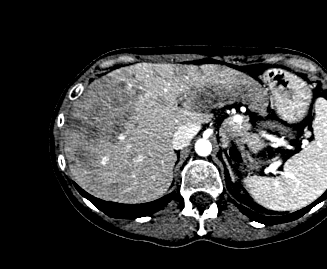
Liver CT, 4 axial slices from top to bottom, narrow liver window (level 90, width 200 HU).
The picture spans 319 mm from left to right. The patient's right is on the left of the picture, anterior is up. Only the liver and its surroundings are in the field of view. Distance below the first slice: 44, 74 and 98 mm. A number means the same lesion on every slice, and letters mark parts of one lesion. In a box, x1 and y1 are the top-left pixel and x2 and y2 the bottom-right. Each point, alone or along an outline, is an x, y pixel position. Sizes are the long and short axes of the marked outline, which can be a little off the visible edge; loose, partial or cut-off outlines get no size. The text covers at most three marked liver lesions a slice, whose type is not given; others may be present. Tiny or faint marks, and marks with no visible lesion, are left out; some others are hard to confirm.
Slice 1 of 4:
At least two marked liver lesions are seen on this slice. (1) Large lobulated hypoattenuating mass lesion in the right liver lobe, at (110, 109). (2) Large lobulated hypoattenuating lesion in the liver, at (203, 98). Lesion 1 measures about 80 HU against about 105 HU in the liver around it. It may consist of adjoining lesions.
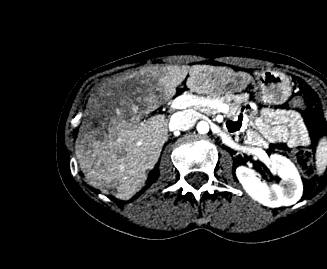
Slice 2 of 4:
There are at least three marked areas on this slice; they are parts of at least two liver lesions. (1a) 10.3 x 4.9 cm hypoattenuating part mainly in the right lobe, outline 144,74 158,79 165,90 165,99 147,111 137,113 134,117 134,122 122,130 115,141 95,141 93,143 94,149 92,154 86,155 80,146 81,135 79,130 97,88 109,81 118,82. (3) 1.1 x 0.9 cm hypoattenuating lesion in the right hepatic lobe, within x1=116 y1=148 x2=126 y2=157. (1b) Hypoattenuating part, in the right liver lobe, toward the back, at (114, 184). Part 1a measures about 65 HU against about 105 HU in the liver around it.
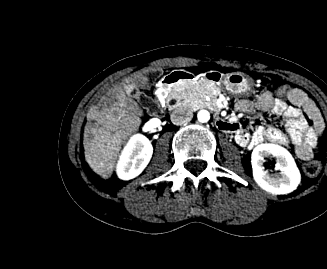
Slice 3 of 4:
At least two marked liver lesions are seen on this slice. (1) Hypoattenuating lesion in the right liver lobe, anteriorly, at (112, 99). This slice passes near its lower end. (4) 0.6 cm hypoattenuating lesion in the right liver lobe, within x1=87 y1=134 x2=92 y2=138. At this size, lesion 4 is too small to characterize. Lesion 1 is hypoattenuating to the liver parenchyma by about 20 HU (70 versus 90 HU).
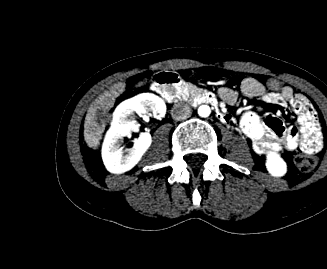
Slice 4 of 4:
(5) A hypoattenuating lesion is seen in the right hepatic lobe; it measures about 1.5 x 1.2 cm on this slice. It is hypoattenuating to the liver parenchyma by about 45 HU (50 versus 95 HU). Location on the image: x1=96 y1=109 x2=107 y2=123.
IMPRESSION: Five marked liver lesions are seen on these slices.